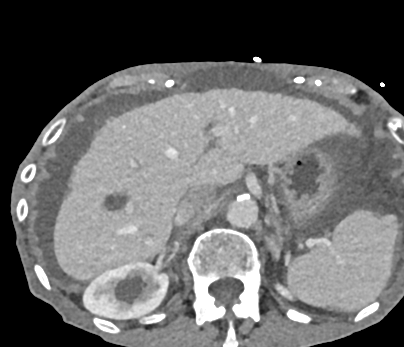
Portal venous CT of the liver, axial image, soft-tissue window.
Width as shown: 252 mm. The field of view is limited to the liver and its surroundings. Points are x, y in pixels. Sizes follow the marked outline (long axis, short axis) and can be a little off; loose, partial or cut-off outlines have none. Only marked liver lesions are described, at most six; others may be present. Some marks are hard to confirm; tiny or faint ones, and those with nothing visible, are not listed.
- Findings: This slice shows a hypoattenuating lesion in the right lobe. It is larger on the slices above.
- Appearance: It is hypoattenuating to the liver parenchyma by about 85 HU (25 versus 110 HU). It is well circumscribed.
- Position: (115, 202).
- Impression: Hypoattenuating lesion in the right lobe on this slice.